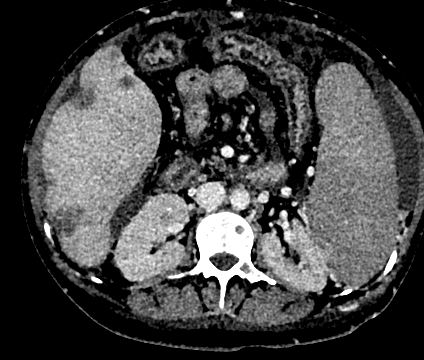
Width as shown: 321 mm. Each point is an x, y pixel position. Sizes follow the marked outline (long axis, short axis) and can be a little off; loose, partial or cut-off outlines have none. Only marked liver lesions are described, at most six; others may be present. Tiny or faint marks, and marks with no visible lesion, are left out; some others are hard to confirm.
Abdominal CT, portal venous phase, transverse slice, narrow liver window (level 70, width 180 HU).
{"findings": "This slice shows four marked areas, which belong to three liver lesions. (1) 28 x 24 mm round hypoattenuating, poorly enhancing lesion in the right hepatic lobe, at (65, 220). (2a) Hypoattenuating, poorly enhancing part, 22 x 18 mm, in the right hepatic lobe, anteriorly, at (85, 96). (2b) Rounded hypoattenuating, poorly enhancing part, 12 x 10 mm, in the liver, at (126, 82). (3) 8 mm hypoattenuating lesion in the liver, at (113, 54).", "appearance": "Lesion 1 is hypoattenuating to the liver parenchyma by about 40 HU (50 versus 90 HU).", "impression": "Multiple liver lesions, up to 2.8 cm here. All are hypoattenuating to the liver."}